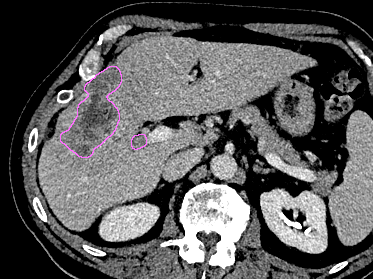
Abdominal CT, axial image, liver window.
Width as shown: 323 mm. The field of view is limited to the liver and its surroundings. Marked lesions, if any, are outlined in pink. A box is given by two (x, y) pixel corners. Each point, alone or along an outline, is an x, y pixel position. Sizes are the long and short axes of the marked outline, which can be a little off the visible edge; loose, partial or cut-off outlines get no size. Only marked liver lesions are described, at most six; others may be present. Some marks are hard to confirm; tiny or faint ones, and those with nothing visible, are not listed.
Description: This slice shows two marked liver lesions. (1) Lobulated hypoattenuating mass lesion, 83 by 36 mm overall, in the right hepatic lobe, at (97, 118). (2) Hypoattenuating lesion, 14 by 11 mm, in the right hepatic lobe, at (138, 141). Lesion 1 is hypoattenuating to the liver parenchyma by about 25 HU (55 versus 80 HU). It may consist of adjoining lesions.
Conclusion: Two liver lesions in the right lobe, the largest 8.3 cm on this slice.